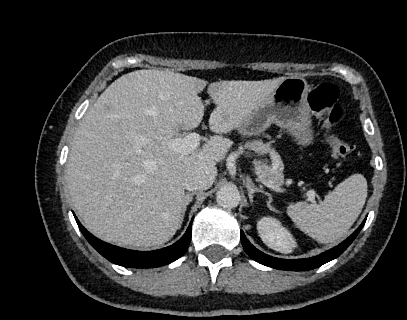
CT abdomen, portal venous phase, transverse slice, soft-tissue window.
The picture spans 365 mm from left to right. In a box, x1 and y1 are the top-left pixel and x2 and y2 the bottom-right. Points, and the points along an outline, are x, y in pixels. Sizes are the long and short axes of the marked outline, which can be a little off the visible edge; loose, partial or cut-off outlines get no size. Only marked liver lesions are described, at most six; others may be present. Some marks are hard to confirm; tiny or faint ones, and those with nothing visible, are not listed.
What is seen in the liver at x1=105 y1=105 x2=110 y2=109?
Hypoattenuating focal lesion in the right liver lobe, anteriorly, about 5 mm. At this size it is too small to characterize.
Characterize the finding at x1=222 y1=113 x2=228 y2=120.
Hypoattenuating lesion in the left hepatic lobe, about 8 by 6 mm. It is too small to characterize.